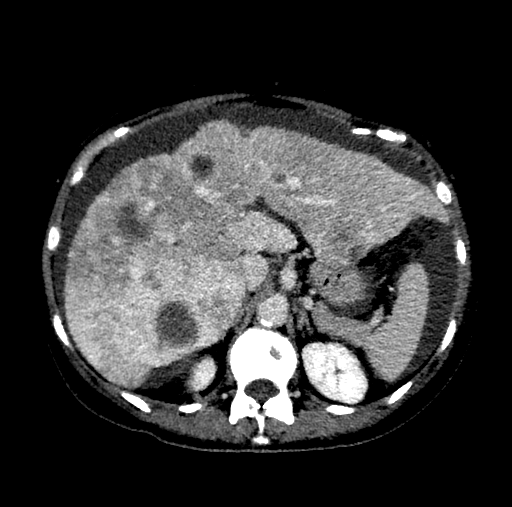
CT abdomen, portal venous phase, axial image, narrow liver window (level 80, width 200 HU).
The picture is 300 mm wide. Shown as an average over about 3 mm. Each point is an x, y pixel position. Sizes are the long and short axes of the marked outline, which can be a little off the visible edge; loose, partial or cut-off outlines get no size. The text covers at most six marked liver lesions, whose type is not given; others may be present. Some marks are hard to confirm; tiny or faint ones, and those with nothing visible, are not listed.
Description: This slice shows at least six marked liver lesions. (1) Rounded hypoattenuating, poorly enhancing focal lesion, 2.8 x 2.5 cm, mostly in the right hepatic lobe, at (176, 326). (2) 2.5 x 2.1 cm rounded hypoattenuating, poorly enhancing lesion in the right hepatic lobe, at (129, 224). (3) Slightly hypoattenuating lesion, mainly in the left lobe, at (344, 243). (4) Slightly hypoattenuating lesion, in the right hepatic lobe, at (111, 269). (5) 1.4 x 1.3 cm round hypoattenuating lesion in the liver, at (202, 167). (6) 0.6 cm hypoattenuating focal lesion in the left liver lobe, at (279, 178). Lesion 6 is too small to characterize. Lesion 1 is hypoattenuating to the liver parenchyma by about 75 HU (45 versus 120 HU).
IMPRESSION: Multiple liver lesions in both lobes. All are hypoattenuating to the liver.